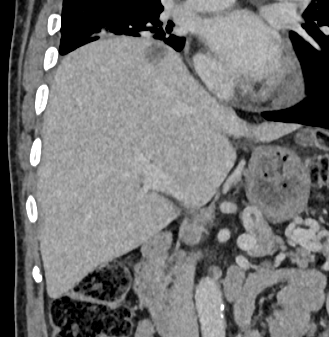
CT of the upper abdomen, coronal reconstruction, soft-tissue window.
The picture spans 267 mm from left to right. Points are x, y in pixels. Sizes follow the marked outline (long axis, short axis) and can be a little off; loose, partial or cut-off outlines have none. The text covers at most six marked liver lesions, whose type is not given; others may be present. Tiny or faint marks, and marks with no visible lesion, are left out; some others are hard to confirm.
This plane shows a hypoattenuating lesion in the right hepatic lobe, about 19 by 17 mm. Its attenuation is about 35 HU; the adjacent liver is about 90 HU.